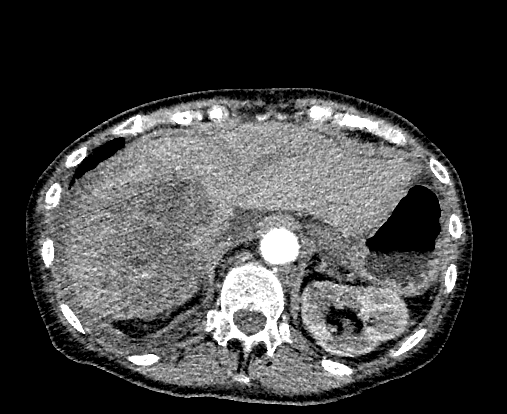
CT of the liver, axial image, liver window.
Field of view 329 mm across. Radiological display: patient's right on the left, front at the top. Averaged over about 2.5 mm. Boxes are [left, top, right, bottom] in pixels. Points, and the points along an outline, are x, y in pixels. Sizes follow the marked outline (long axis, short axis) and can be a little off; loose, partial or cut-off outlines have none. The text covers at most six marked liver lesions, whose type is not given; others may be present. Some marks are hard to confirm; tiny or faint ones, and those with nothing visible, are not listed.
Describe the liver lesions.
There is a large lobulated mass lesion mainly in the right lobe.
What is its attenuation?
Its outline is notched, as when neighboring lesions touch.
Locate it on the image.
Location on the image: (164, 209).